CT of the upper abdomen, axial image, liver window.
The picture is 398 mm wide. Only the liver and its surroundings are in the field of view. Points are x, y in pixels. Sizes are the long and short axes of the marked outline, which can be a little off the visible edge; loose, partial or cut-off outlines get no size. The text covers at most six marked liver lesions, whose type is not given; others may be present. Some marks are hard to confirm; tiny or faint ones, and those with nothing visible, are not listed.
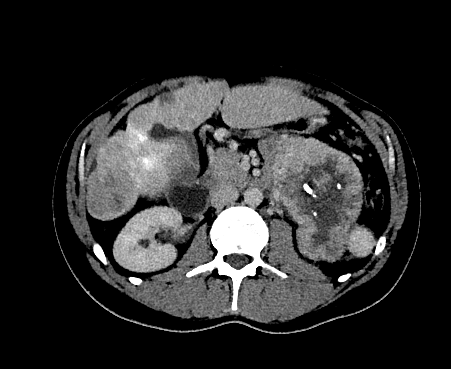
Description: At least two marked liver lesions are seen on this slice. (1) Hypoattenuating lesion, in the right liver lobe, at (107, 194). (2) Hypoattenuating focal lesion, in the liver, at (164, 100). Lesion 1 measures about 65 HU against about 85 HU in the liver around it.
Conclusion: Multiple liver lesions.